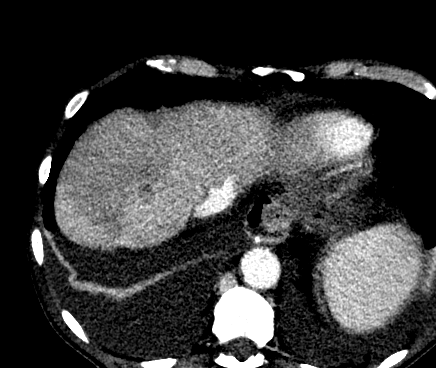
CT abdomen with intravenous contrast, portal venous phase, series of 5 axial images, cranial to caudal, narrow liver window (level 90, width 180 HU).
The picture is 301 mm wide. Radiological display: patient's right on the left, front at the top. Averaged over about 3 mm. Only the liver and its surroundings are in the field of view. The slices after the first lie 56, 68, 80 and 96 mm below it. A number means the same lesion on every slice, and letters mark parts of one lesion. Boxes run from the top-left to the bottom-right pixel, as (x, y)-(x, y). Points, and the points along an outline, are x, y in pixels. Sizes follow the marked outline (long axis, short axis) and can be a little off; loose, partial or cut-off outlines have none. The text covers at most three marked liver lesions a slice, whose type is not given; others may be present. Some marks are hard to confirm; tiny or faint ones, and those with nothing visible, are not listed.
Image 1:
(1) This slice shows a large faintly hypoattenuating lesion mainly in the right lobe. It is hypoattenuating to the liver parenchyma by about 15 HU (85 versus 100 HU). It could be a cluster of lesions or two adjacent lesions that have merged. Location on the image: (108, 178).
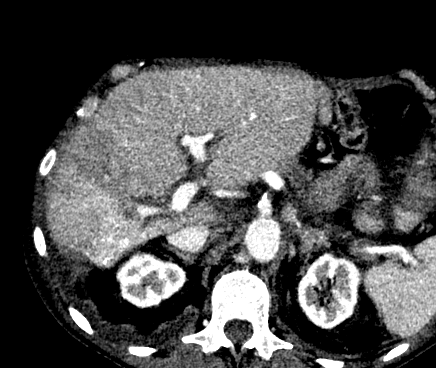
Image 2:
(1) There is a hypoattenuating mass lesion in the right liver lobe. It measures about 85 HU against about 105 HU in the liver around it. Position: (94, 158).
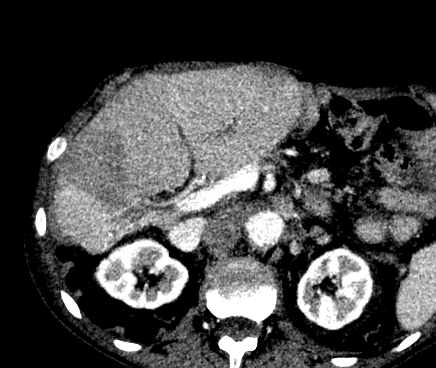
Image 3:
(1) A hypoattenuating mass is seen in the right hepatic lobe; it measures about 5.7 x 4.6 cm on this slice. It measures about 85 HU against about 110 HU in the liver around it. It lies within (62, 129)-(128, 207).
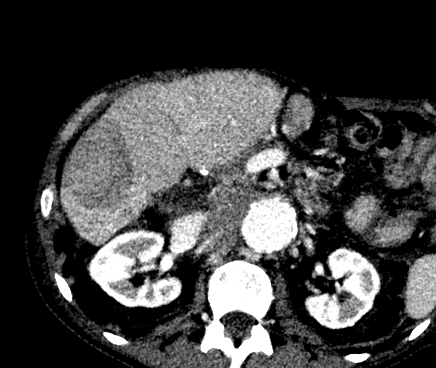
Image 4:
(1) Hypoattenuating mass lesion in the right hepatic lobe, about 5.9 x 4.7 cm. It measures about 90 HU against about 110 HU in the liver around it. Location on the image: (65, 125)-(132, 207).
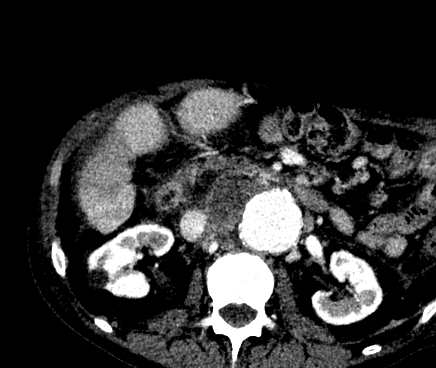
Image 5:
(1) Faintly hypoattenuating mass in the right lobe. Its attenuation is about 95 HU; the adjacent liver is about 110 HU. Location on the image: (104, 171).
Conclusion: These slices show one marked liver lesion in the right lobe.